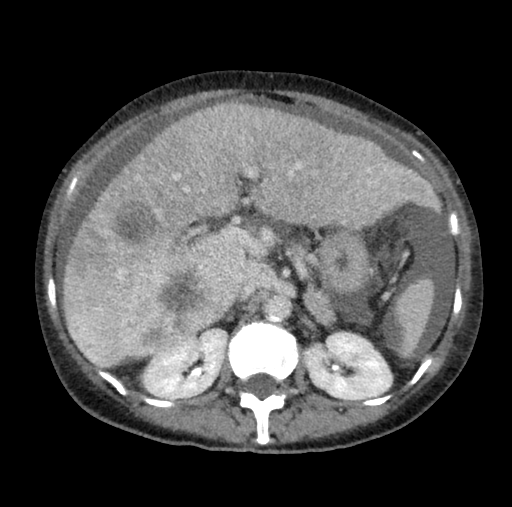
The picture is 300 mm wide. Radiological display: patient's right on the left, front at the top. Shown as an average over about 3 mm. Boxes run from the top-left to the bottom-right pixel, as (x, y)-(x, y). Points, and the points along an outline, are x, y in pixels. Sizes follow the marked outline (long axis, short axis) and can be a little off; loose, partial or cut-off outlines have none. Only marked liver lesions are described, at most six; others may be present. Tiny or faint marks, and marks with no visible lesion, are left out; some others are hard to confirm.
CT of the upper abdomen, portal venous phase, axial image, soft-tissue window.
Description: At least two marked liver lesions are seen on this slice. (1) Lobulated hypoattenuating mass lesion mainly in the right lobe, 53 x 26 mm overall, outline (184, 268) (193, 268) (199, 275) (201, 286) (205, 294) (205, 301) (200, 308) (189, 313) (185, 317) (183, 329) (174, 335) (169, 345) (164, 347) (149, 346) (143, 341) (144, 334) (156, 325) (169, 325) (172, 322) (171, 315) (158, 300) (160, 289) (170, 274). (2) 28 x 26 mm rounded hypoattenuating, poorly enhancing focal lesion mostly in the right hepatic lobe, within (111, 201)-(157, 244). Lesion 1 measures about 60 HU against about 120 HU in the liver around it. It enhances only in part, measuring from about 20 to 105 HU. It could be a cluster of lesions or two adjacent lesions that have merged.
Summary: Multiple liver lesions in the right lobe, up to 5.3 cm here.